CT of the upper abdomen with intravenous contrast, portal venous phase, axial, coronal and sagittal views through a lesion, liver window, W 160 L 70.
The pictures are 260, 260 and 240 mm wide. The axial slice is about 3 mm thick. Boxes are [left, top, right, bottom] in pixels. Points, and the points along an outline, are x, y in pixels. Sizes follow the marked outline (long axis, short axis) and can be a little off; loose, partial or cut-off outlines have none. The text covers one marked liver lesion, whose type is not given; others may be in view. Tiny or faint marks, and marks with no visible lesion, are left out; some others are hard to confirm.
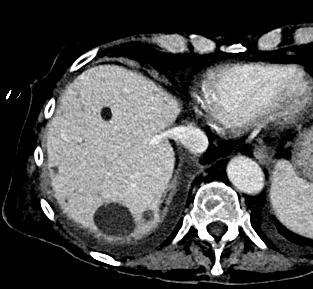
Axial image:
A hypoattenuating lesion is seen in the right liver lobe; it measures about 12 x 9 mm on this slice. It measures about 5 HU against about 100 HU in the liver around it. It is well defined. Location on the image: [101, 107, 111, 120].
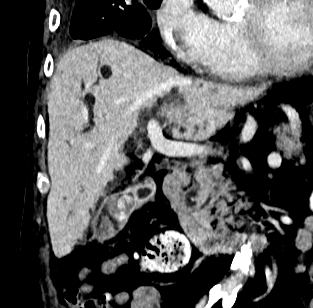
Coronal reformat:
12 x 9 mm. Its bounding box is [101, 65, 111, 79].
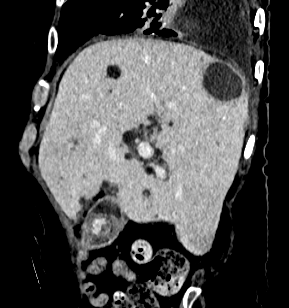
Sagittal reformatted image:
13 x 11 mm. Its bounding box is [107, 65, 120, 79].
Conclusion: The lesion is 0.9 x 1.2 x 1.2 cm in extent (transverse x anteroposterior x craniocaudal), about 0.66 mL.